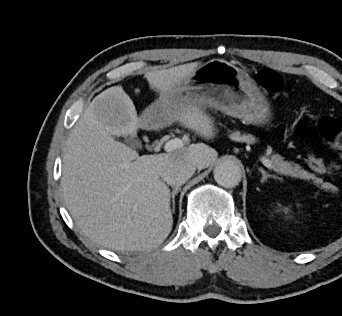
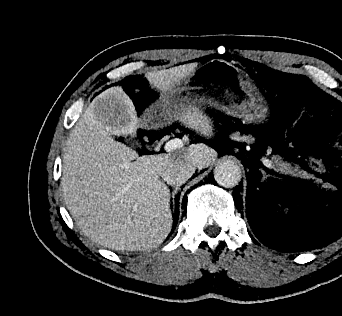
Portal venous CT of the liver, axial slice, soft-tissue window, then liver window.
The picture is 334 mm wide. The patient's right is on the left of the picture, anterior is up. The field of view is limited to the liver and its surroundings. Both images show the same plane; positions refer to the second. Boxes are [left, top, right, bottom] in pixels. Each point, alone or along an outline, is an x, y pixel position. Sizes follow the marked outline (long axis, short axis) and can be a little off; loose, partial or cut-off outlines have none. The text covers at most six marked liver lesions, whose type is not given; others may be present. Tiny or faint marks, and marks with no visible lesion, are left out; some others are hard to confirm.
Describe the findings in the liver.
A rounded hypoattenuating mass lesion is seen in the right liver lobe; it measures about 3.9 x 3.3 cm on this slice.
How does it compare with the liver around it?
Its attenuation is about 70 HU; the adjacent liver is about 90 HU.
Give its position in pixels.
Its outline runs through 107,95 114,95 121,99 127,107 127,112 130,118 130,120 125,125 122,125 114,130 108,129 93,114 94,104 99,99.